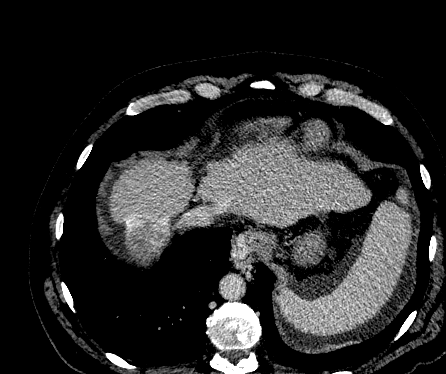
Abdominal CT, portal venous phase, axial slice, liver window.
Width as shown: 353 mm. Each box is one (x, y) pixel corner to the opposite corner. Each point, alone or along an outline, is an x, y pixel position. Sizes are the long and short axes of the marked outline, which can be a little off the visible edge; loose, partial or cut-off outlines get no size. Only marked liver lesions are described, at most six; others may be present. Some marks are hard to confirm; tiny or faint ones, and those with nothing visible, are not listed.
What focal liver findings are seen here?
There is a mildly hypoattenuating focal lesion mostly in the right hepatic lobe. This slice passes near its upper end.
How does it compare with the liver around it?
It measures about 70 HU against about 85 HU in the liver around it.
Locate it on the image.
It lies at (143, 234).